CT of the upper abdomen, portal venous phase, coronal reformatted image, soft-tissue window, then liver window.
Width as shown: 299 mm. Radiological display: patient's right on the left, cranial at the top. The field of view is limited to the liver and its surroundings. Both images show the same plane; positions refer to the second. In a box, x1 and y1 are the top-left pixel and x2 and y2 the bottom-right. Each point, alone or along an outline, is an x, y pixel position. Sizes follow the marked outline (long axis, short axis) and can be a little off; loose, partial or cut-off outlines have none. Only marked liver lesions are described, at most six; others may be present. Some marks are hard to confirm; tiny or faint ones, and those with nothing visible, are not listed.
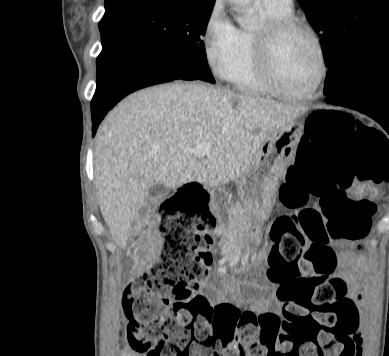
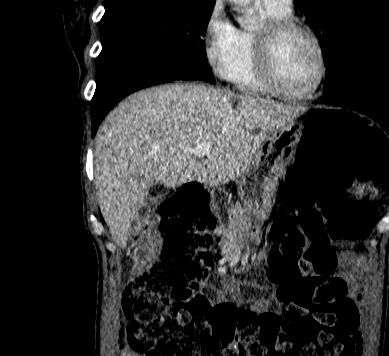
On this image: Two focal liver lesions are marked on this plane. (1) 11 x 10 mm round hypoattenuating lesion in the left lobe, outline 231,95 237,95 241,99 240,105 236,108 233,108 228,102 229,96. (2) 7 mm hypoattenuating focal lesion in the left hepatic lobe, within x1=251 y1=128 x2=259 y2=134. Lesion 1 measures about 65 HU against about 110 HU in the liver around it.
Impression: Multiple liver lesions in the left lobe, up to 1.1 cm here.